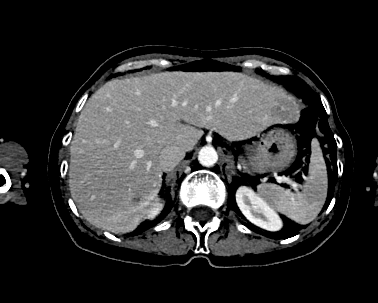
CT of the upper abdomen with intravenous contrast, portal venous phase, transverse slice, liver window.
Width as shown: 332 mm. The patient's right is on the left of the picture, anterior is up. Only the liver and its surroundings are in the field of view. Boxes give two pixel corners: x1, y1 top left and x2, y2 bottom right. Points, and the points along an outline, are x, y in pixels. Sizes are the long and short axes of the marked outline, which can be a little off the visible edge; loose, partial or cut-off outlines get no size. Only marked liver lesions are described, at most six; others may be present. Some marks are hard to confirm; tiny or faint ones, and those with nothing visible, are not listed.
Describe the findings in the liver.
There is a faintly hypoattenuating focal lesion in the left hepatic lobe.
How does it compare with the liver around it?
Its attenuation is about 95 HU; the adjacent liver is about 105 HU.
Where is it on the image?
Location on the image: (282, 110).